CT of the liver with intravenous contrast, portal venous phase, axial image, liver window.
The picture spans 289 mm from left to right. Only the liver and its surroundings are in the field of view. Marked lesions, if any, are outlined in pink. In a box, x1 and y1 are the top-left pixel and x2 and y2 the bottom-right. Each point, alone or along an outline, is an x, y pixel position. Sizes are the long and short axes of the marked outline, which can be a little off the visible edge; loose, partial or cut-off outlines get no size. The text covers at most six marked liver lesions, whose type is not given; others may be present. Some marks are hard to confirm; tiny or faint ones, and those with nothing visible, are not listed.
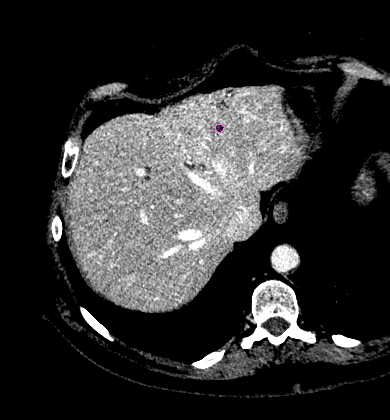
Findings: There is a hypoattenuating focal lesion in the liver, measuring about 6 mm.
Summary: Hypoattenuating focal lesion in the liver, up to 6 mm here.